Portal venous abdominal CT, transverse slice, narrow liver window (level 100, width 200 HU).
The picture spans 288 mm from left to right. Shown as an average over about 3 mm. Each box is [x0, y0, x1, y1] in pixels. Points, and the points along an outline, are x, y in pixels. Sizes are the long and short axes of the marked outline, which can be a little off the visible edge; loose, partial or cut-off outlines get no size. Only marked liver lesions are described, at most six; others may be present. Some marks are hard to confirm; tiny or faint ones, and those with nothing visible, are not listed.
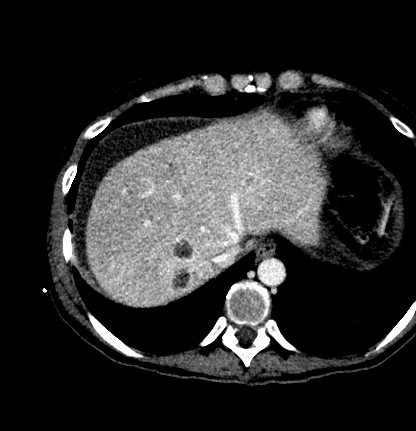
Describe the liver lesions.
Two focal liver lesions are marked on this slice. (1) Rounded poorly enhancing, hypoattenuating focal lesion, 1.3 x 1.2 cm, in the right hepatic lobe, within [175, 241, 192, 257]. (2) 1.3 x 1.0 cm oval hypoattenuating, poorly enhancing focal lesion in the right hepatic lobe, posteriorly, within [173, 271, 188, 287].
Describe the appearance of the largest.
Lesion 1 measures about 55 HU against about 135 HU in the liver around it. It is well circumscribed.